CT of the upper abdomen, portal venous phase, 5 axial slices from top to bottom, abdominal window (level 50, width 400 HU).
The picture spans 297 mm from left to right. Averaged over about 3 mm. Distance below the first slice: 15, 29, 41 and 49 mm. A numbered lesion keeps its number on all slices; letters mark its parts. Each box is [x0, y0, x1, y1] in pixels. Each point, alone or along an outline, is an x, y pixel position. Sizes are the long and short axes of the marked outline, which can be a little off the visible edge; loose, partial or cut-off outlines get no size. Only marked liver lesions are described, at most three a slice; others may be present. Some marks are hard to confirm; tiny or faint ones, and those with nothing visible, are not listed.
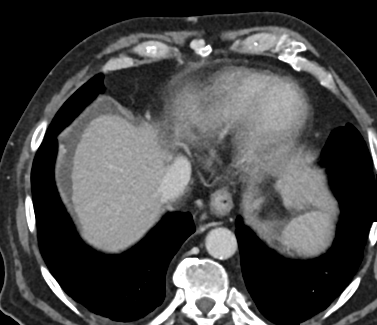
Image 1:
No marked lesion here. The liver measures about 100 HU.
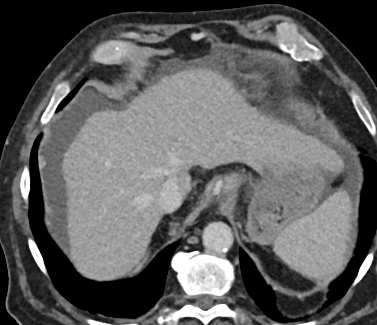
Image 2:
No liver lesion is outlined on this slice. Liver attenuation is about 95 HU.
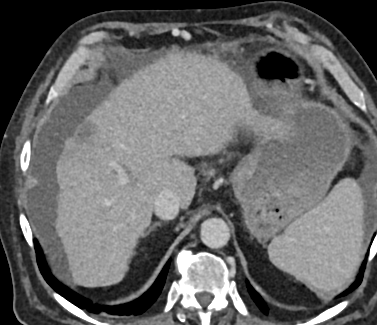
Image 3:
(1) There is an oval poorly enhancing, hypoattenuating lesion in the right hepatic lobe, measuring about 19 x 14 mm. It measures about 45 HU against about 90 HU in the liver around it. It lies within [75, 121, 95, 142].
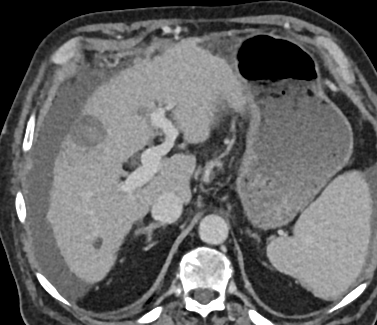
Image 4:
Three focal liver lesions are marked on this slice. (1) Round hypoattenuating, poorly enhancing mass, 30 x 28 mm, mostly in the right hepatic lobe, within [69, 114, 106, 148]. (2) 10 x 9 mm poorly enhancing, hypoattenuating focal lesion in the liver, within [136, 106, 147, 116]. (3) Ovoid hypoattenuating focal lesion, 10 x 7 mm, in the right liver lobe, toward the back, within [93, 237, 102, 249]. Lesion 1 is hypoattenuating to the liver parenchyma by about 50 HU (40 versus 90 HU).
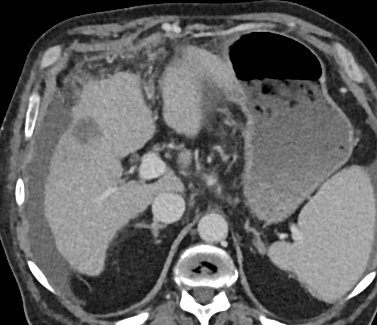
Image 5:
(1) Hypoattenuating, poorly enhancing lesion mainly in the right lobe, about 24 x 22 mm. Its attenuation is about 40 HU; the adjacent liver is about 90 HU. Position: [71, 117, 101, 144].
Conclusion: The scan holds three marked liver lesions. The largest has a longest axial diameter of 30 mm over all slices, spans 27 mm from top to bottom and holds about 11 mL.